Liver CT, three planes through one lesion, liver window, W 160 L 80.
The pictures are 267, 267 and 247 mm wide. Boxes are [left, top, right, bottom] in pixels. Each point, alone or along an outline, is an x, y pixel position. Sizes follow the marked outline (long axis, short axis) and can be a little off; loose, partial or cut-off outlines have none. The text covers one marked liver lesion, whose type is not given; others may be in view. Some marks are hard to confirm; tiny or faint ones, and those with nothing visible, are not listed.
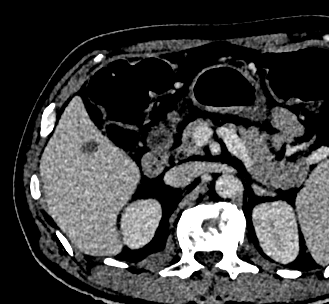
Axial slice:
This slice shows an oval hypoattenuating focal lesion in the right hepatic lobe, about 15 x 11 mm. Its attenuation is about 45 HU; the adjacent liver is about 95 HU. Its outline runs through 89,140 94,140 98,144 97,150 92,153 83,152 81,150 81,145.
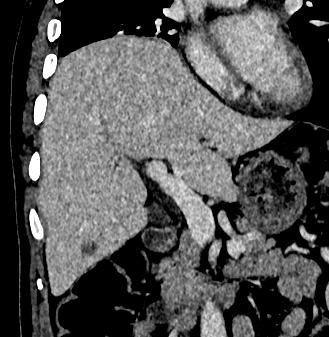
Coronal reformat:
15 x 13 mm. Its outline runs through 87,241 95,241 98,245 98,249 95,254 89,256 82,254 81,246.
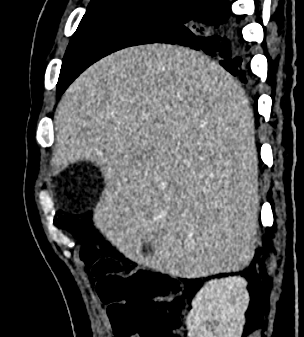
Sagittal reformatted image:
14 x 12 mm. Its outline runs through 144,241 149,241 152,244 153,246 152,255 145,256 141,253 140,249 142,242.
Conclusion: The lesion spans 15 mm transverse, 11 mm anteroposterior and 13 mm craniocaudal, volume about 1.2 mL.